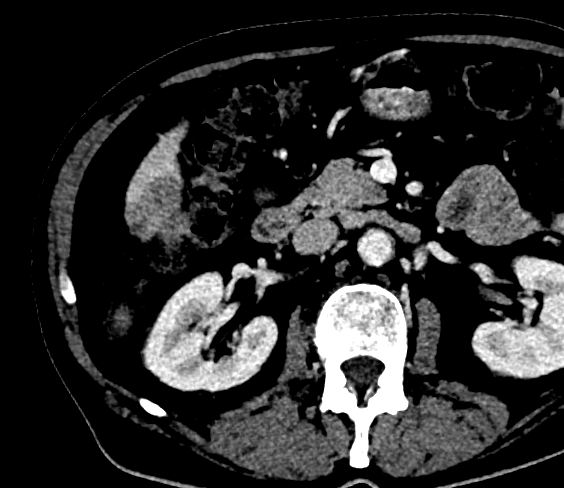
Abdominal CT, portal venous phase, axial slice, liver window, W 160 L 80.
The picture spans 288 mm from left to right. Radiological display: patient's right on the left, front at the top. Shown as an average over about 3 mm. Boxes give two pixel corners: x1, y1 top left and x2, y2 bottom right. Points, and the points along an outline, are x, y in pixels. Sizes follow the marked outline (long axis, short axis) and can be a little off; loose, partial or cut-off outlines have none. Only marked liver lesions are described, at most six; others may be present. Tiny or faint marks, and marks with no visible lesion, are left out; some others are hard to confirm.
Findings: Rounded mass lesion in the right lobe, abutting the liver capsule. It is larger on the slices above. Location on the image: (155, 211).
IMPRESSION: Rounded mass lesion in the right lobe on this slice.